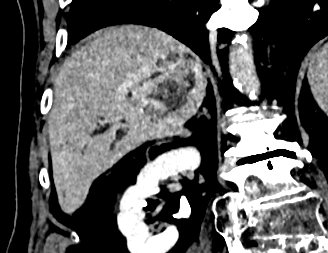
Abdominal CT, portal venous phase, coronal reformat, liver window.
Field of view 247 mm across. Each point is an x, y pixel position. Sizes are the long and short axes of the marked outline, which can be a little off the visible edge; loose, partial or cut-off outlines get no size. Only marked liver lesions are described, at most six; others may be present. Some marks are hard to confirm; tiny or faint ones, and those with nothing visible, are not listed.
{"findings": "A large hypoattenuating lesion is seen in the right hepatic lobe.", "appearance": "It is hypoattenuating to the liver parenchyma by about 40 HU (65 versus 105 HU). It enhances only in part, measuring from about 20 to 115 HU. It may consist of adjoining lesions.", "position": "(174, 93).", "impression": "Large hypoattenuating lesion in the right hepatic lobe on this plane."}